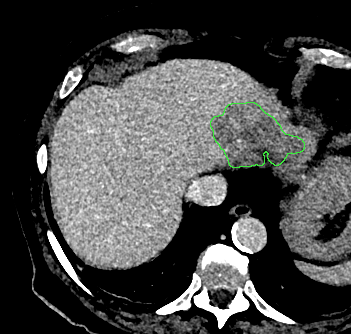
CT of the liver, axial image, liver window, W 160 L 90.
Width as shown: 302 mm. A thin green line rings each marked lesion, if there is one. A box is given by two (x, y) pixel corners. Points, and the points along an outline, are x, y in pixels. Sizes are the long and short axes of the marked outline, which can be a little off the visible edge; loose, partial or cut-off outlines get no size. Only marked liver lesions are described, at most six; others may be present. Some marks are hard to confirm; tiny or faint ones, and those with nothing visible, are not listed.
FINDINGS: Hypoattenuating mass in the left hepatic lobe, about 8.2 x 5.7 cm. It is hypoattenuating to the liver parenchyma by about 20 HU (80 versus 100 HU).
Impression: Hypoattenuating mass in the left hepatic lobe, up to 8.2 cm here.